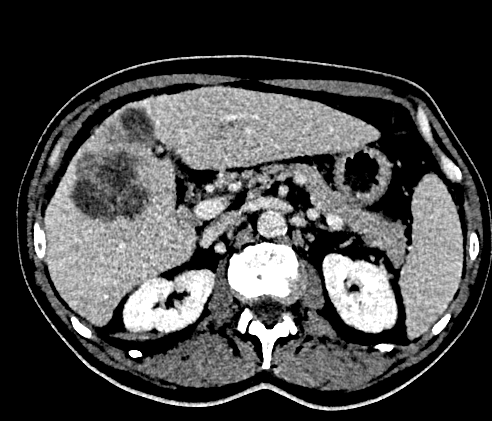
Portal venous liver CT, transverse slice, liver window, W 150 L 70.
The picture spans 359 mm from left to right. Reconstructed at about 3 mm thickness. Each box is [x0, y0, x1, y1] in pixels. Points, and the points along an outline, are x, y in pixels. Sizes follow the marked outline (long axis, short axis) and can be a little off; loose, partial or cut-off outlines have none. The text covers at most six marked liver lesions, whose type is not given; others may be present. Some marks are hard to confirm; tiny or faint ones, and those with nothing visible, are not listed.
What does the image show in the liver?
One marked liver lesion appears as at least two separate parts on this slice. (1a) Large hypoattenuating, poorly enhancing part, in the right hepatic lobe, at (108, 186). It is larger on the slices above. (1b) Poorly enhancing, hypoattenuating part mainly in the right lobe, at (136, 128). It is larger on the slices above.
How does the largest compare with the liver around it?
Part 1a is hypoattenuating to the liver parenchyma by about 55 HU (40 versus 95 HU).